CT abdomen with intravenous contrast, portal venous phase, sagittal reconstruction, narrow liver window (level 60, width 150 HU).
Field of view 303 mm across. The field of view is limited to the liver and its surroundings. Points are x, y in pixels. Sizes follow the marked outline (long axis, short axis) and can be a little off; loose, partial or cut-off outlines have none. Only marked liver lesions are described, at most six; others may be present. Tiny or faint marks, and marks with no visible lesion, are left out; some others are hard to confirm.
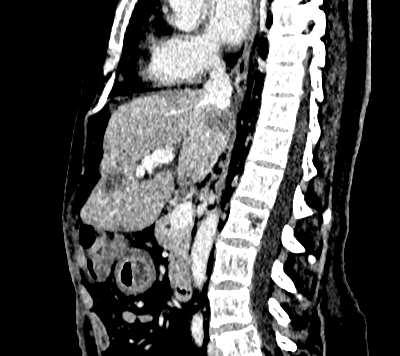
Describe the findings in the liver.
This plane shows two marked liver lesions. (1) Round hypoattenuating, poorly enhancing lesion, 2.1 x 1.8 cm, in the left lobe, at (113, 180). (2) 1.9 x 1.6 cm poorly enhancing, hypoattenuating focal lesion in the liver, at (220, 122).
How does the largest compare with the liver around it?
Lesion 1's attenuation is about 45 HU; the adjacent liver is about 85 HU.